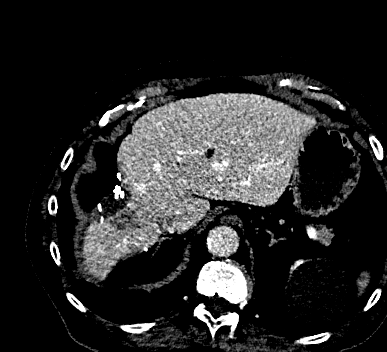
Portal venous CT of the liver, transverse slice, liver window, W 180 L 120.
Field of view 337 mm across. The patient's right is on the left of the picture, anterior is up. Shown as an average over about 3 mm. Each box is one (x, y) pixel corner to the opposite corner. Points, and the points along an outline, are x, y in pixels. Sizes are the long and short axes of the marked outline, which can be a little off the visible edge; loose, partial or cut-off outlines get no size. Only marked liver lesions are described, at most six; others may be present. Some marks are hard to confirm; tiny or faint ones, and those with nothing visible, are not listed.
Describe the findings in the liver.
Two marked liver lesions are seen on this slice. (1) Hypoattenuating lesion in the liver, at (128, 218). (2) 8 mm hypoattenuating lesion in the liver, within (206, 149) to (213, 157). Lesion 2 is too small to characterize.
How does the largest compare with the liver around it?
Lesion 1 measures about 90 HU against about 125 HU in the liver around it.